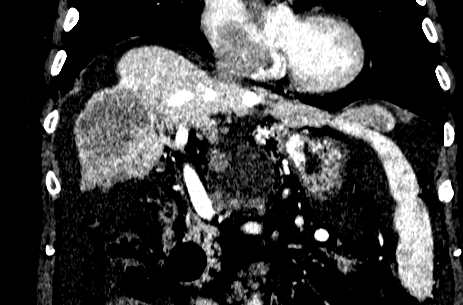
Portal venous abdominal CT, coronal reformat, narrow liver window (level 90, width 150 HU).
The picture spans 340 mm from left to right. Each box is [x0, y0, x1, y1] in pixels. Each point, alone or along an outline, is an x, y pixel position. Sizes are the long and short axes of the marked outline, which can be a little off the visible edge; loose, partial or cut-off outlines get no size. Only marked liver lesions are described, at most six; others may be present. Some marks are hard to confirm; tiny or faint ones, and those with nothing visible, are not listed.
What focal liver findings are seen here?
This plane shows an oval hypoattenuating lesion in the right hepatic lobe, about 6.2 x 4.6 cm.
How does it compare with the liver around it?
It is hypoattenuating to the liver parenchyma by about 30 HU (85 versus 115 HU).
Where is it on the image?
Its edge follows 114,89 131,90 138,95 142,99 147,110 148,122 140,132 139,141 124,156 116,158 112,157 99,162 98,164 92,164 82,152 80,147 77,135 78,121 89,103 97,95 104,93 105,91.